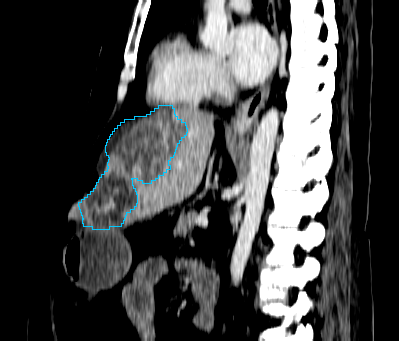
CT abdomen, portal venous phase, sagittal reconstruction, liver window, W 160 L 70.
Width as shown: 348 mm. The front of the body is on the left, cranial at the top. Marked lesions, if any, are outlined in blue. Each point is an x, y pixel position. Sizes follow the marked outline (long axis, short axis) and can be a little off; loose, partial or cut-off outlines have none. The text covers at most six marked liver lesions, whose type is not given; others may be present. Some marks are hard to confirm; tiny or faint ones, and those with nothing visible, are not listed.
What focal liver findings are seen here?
There is a hypoattenuating mass lesion in the left liver lobe, subcapsular, measuring about 128 x 58 mm overall.
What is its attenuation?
It is hypoattenuating to the liver parenchyma by about 35 HU (50 versus 85 HU). It enhances only in part, measuring from about 20 to 75 HU. It could be a cluster of lesions or two adjacent lesions that have merged.